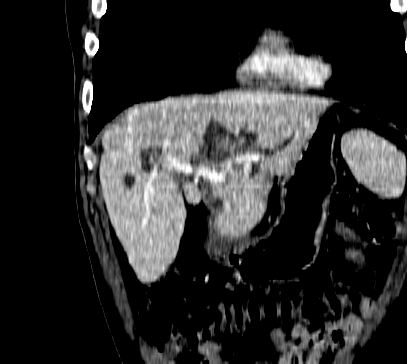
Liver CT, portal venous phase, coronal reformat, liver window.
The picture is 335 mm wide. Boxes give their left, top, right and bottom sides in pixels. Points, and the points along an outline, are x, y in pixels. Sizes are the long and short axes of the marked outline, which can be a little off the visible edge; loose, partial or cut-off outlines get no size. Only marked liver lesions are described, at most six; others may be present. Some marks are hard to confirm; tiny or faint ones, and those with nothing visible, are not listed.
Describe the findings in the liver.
This plane shows four marked areas, which belong to three liver lesions. (1a) Large lobulated heterogeneously enhancing part, in the left lobe, at (239, 151). (1b) Hypoattenuating, poorly enhancing part, 24 by 16 mm, in the liver, within left=141, top=146, right=161, bottom=172. (2) Poorly enhancing, hypoattenuating lesion, in the left lobe, at (214, 205). This plane passes near its edge. (3) 13 by 10 mm hypoattenuating focal lesion in the right lobe, within left=122, top=173, right=134, bottom=187.
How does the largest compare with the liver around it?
Part 1a enhances only in part, measuring from about 35 to 140 HU. It may consist of adjoining lesions.